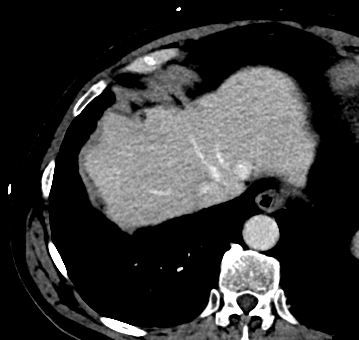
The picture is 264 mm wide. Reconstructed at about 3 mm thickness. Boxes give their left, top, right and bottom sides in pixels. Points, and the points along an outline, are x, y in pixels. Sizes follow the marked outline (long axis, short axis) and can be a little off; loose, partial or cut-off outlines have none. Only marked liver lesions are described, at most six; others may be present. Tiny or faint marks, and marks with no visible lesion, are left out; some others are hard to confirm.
CT of the liver, portal venous phase, axial slice, narrow liver window (level 90, width 200 HU).
- Findings: Hypoattenuating focal lesion in the liver, about 6 mm. It is too small to characterize.
- Position: It lies within left=139, top=113, right=145, bottom=120.
- Impression: Hypoattenuating focal lesion in the liver, 6 mm on this slice.